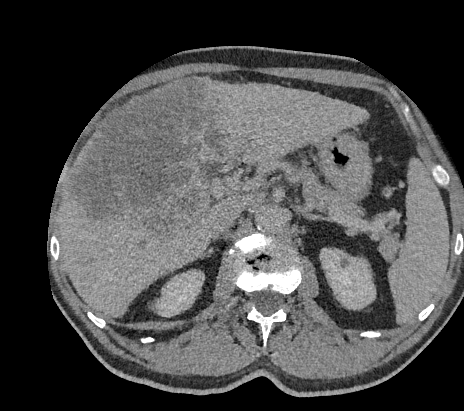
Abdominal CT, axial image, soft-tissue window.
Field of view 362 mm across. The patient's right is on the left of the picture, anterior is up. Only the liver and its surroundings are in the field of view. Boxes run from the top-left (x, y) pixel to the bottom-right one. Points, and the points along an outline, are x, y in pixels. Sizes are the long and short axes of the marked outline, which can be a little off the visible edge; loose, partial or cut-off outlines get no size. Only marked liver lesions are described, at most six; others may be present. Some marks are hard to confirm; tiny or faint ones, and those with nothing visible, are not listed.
- Findings: This slice shows a hypoattenuating mass mostly in the right hepatic lobe, about 142 by 100 mm.
- Appearance: It measures about 35 HU against about 75 HU in the liver around it.
- Position: Its outline runs through 192,78 203,80 214,91 230,136 224,157 214,156 203,145 196,149 199,173 193,184 200,193 197,209 164,239 151,237 126,214 103,222 84,216 68,193 68,178 82,162 101,124 109,115 177,89.
- Impression: Hypoattenuating mass mostly in the right hepatic lobe, 14.2 cm on this slice.